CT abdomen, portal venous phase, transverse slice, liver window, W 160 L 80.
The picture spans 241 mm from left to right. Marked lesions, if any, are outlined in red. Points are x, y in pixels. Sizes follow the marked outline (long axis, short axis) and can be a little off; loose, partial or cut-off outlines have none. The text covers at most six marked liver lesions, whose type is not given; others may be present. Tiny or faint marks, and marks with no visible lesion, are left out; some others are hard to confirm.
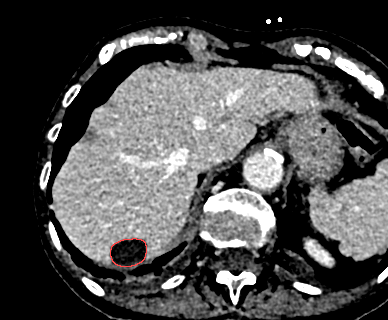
On this image: An ovoid hypoattenuating focal lesion is seen in the right hepatic lobe, toward the back; it measures about 2.2 x 1.7 cm on this slice. It is hypoattenuating to the liver parenchyma by about 100 HU (5 versus 105 HU). It is well circumscribed.
Impression: Ovoid hypoattenuating focal lesion, 2.2 cm, in the right hepatic lobe.